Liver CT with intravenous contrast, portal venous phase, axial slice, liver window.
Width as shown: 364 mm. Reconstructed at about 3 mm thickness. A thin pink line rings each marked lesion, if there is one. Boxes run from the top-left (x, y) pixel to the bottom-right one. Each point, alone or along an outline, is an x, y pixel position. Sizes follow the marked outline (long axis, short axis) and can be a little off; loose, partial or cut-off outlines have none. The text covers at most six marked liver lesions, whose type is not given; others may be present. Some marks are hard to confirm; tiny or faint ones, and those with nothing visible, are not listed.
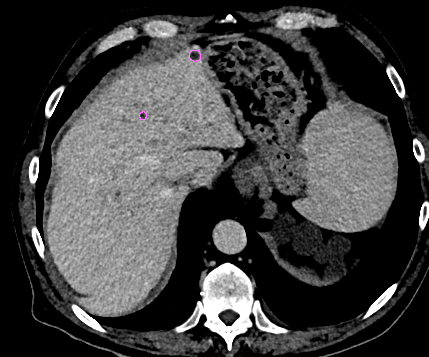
Description: Two marked liver lesions are seen on this slice. (1) 0.9 cm hypoattenuating lesion in the left liver lobe, at (194, 55). (2) Hypoattenuating lesion, 0.6 cm, in the liver, at (142, 115). Both are too small to characterize.
Summary: Multiple liver lesions, up to 9 mm here.